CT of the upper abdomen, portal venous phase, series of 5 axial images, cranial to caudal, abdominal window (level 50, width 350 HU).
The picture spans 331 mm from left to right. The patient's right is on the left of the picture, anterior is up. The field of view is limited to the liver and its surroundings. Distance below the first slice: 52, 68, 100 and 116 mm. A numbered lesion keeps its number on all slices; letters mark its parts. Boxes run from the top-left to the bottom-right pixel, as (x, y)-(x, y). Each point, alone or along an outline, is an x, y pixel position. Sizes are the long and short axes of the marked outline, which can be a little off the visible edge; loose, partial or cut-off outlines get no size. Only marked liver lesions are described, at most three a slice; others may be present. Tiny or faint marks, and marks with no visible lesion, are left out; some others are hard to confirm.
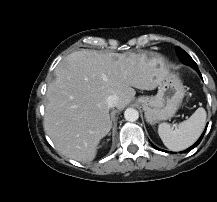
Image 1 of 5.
This slice shows at least six marked liver lesions. (1) Hypoattenuating, poorly enhancing lesion, in the left lobe, at (149, 56). (2) Hypoattenuating lesion, in the right hepatic lobe, toward the front, at (65, 64). It is larger on the slices below. (3) Hypoattenuating, poorly enhancing lesion, in the left liver lobe, at (115, 58). It is larger on the slices below. Lesion 1 is hypoattenuating to the liver parenchyma by about 50 HU (45 versus 95 HU).
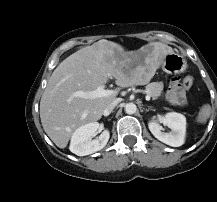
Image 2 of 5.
(3) Large hypoattenuating, poorly enhancing lesion mostly in the left hepatic lobe. It is hypoattenuating to the liver parenchyma by about 30 HU (60 versus 90 HU). It may consist of adjoining lesions. Position: (126, 63).
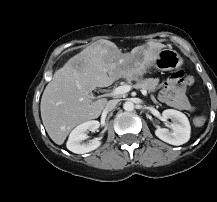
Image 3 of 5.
This slice shows two marked areas that join into one lesion outside it. (3a) Large hypoattenuating part mostly in the left hepatic lobe, at (120, 64). (3b) 2.5 x 2.4 cm round hypoattenuating part in the liver, within (70, 56)-(85, 71). Part 3a's attenuation is about 70 HU; the adjacent liver is about 90 HU. It could be a cluster of lesions or two adjacent lesions that have merged.
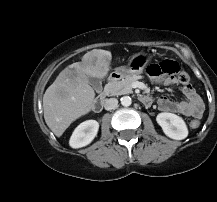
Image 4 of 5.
(3) This slice shows a large hypoattenuating lesion mainly in the right lobe. Its attenuation is about 70 HU; the adjacent liver is about 90 HU. It may consist of adjoining lesions. It lies at (71, 78).
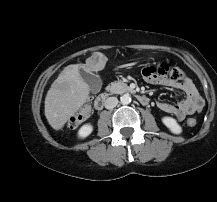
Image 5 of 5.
This slice shows two marked areas that join into one lesion outside it. (3a) Oval hypoattenuating part, in the liver, at (95, 61). It is larger on the slices above. (3b) Oval hypoattenuating part, in the right lobe, at (64, 85). This slice passes near its lower end. Part 3a's attenuation is about 70 HU; the adjacent liver is about 90 HU.
Summary: These slices show six marked liver lesions in both lobes.